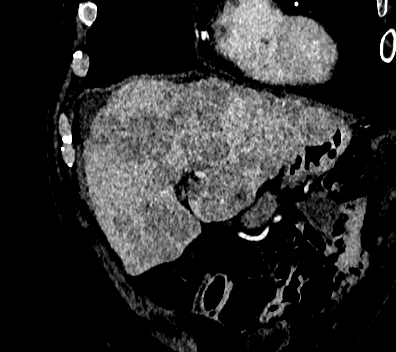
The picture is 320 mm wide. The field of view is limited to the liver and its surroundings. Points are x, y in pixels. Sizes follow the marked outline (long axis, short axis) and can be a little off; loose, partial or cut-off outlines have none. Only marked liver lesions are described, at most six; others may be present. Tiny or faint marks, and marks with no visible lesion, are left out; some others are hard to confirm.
Liver CT with intravenous contrast, portal venous phase, coronal reformat, liver window, W 180 L 80.
On this image: One marked liver lesion appears as at least four separate parts on this plane. (1a) Large hypoattenuating part, mainly in the left lobe, at (144, 137). (1b) Large hypoattenuating part, in the liver, at (154, 237). (1c) Hypoattenuating part in the left liver lobe, at (289, 109). (1d) Mildly hypoattenuating part in the left hepatic lobe, at (285, 132). Part 1a's attenuation is about 70 HU; the adjacent liver is about 90 HU. It could be a cluster of lesions or two adjacent lesions that have merged.